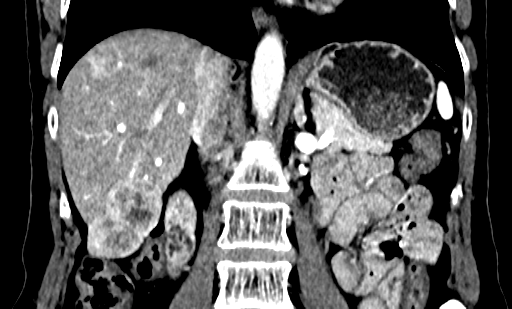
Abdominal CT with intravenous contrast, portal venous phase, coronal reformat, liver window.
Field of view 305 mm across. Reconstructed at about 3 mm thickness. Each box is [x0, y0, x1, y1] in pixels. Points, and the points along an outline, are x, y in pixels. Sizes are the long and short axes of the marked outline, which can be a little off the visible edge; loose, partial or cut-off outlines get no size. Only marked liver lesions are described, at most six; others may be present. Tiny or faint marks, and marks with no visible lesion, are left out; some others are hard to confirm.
Description: Two focal liver lesions are marked on this plane. (1) Lesion with heterogeneous contrast enhancement in the right lobe, subcapsular, at (138, 208). (2) Hyperattenuating lesion, in the right liver lobe, at (102, 60). Lesion 1's values run from about 50 to 130 HU. Its outline is notched, as when neighboring lesions touch.
Summary: Two liver lesions in the right lobe on this plane.